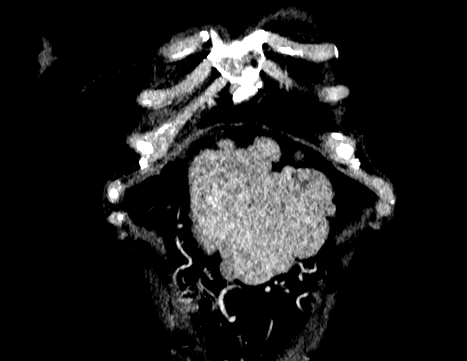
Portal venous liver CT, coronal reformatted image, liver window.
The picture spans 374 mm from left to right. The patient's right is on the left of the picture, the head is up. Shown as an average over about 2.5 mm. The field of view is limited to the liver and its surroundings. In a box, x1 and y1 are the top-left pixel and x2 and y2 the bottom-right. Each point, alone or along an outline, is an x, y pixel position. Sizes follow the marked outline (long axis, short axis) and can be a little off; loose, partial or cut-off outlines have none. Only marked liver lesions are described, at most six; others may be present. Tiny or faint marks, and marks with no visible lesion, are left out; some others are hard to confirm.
Hypoattenuating lesion in the left lobe. It is hypoattenuating to the liver parenchyma by about 35 HU (70 versus 105 HU). Position: (302, 181).